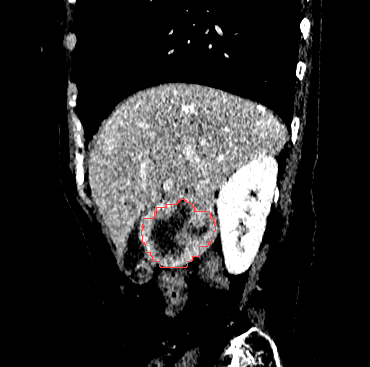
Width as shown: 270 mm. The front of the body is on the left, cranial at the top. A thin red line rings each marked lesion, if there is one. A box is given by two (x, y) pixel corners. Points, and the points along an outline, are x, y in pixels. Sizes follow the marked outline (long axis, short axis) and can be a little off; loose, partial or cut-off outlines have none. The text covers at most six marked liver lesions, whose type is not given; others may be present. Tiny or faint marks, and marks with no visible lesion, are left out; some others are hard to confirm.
CT of the liver with intravenous contrast, portal venous phase, sagittal reformatted image, narrow liver window (level 100, width 150 HU).
A heterogeneously enhancing lesion is seen in the right lobe; it measures about 54 x 47 mm on this plane. It enhances only in part, measuring from about 20 to 135 HU.